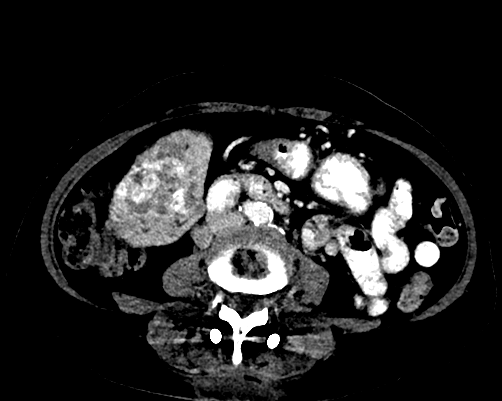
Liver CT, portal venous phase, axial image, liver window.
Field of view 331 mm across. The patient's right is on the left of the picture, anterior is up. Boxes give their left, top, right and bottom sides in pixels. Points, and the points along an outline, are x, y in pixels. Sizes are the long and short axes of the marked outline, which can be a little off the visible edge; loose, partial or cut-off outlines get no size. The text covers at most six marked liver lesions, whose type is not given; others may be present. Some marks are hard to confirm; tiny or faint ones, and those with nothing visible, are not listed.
- Findings: A large mass is seen mostly in the right hepatic lobe, subcapsular.
- Appearance: It shows heterogeneous contrast enhancement, from about 80 to 180 HU.
- Position: (158, 200).
- Impression: Large mass mostly in the right hepatic lobe on this slice.